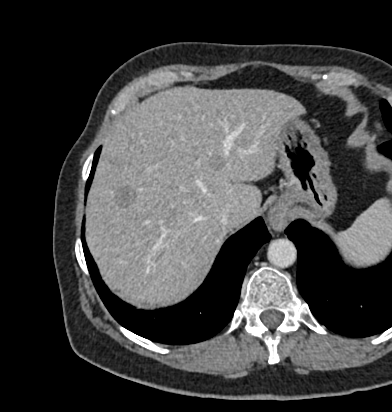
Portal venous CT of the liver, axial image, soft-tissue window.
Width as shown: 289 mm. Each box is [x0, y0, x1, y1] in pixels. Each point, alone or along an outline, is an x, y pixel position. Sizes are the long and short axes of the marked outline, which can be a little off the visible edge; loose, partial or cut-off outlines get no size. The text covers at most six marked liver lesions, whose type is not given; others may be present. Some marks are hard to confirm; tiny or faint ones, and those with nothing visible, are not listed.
{"findings": "Three focal liver lesions are marked on this slice. (1) Rounded poorly enhancing, hypoattenuating focal lesion, 17 by 16 mm, in the right hepatic lobe, within [114, 186, 136, 207]. (2) Hypoattenuating lesion, 11 by 11 mm, in the liver, within [210, 156, 224, 169]. (3) Hypoattenuating lesion, in the right hepatic lobe, at (173, 213). It is larger on the slices above.", "appearance": "Lesion 1 is hypoattenuating to the liver parenchyma by about 35 HU (55 versus 90 HU).", "impression": "Multiple liver lesions, up to 1.7 cm here. All are hypoattenuating to the liver."}